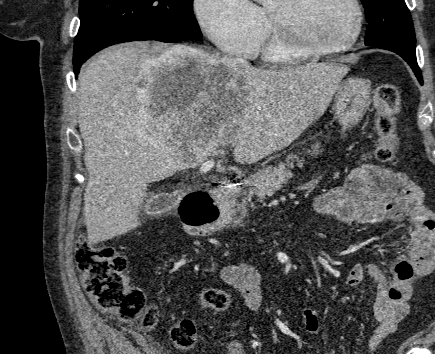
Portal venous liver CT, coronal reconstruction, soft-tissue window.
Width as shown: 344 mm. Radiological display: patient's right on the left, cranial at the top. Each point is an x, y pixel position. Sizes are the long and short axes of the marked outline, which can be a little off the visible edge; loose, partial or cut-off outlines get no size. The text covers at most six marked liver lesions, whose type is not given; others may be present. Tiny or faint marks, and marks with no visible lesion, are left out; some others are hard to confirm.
Findings: There is a large lobulated hypoattenuating mass in the liver. Its attenuation is about 50 HU; the adjacent liver is about 95 HU. It enhances only in part, measuring from about 10 to 115 HU. Its outline is notched, as when neighboring lesions touch. Location on the image: (201, 98).
IMPRESSION: Large lobulated hypoattenuating mass in the liver on this plane.